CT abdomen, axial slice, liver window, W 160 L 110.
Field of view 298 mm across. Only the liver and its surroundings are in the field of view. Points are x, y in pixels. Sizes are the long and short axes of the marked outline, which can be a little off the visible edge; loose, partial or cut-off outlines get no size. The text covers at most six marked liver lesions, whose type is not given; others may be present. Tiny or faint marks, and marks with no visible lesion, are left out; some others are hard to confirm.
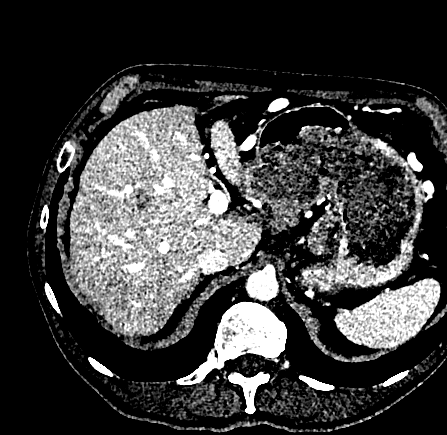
This slice shows a hypoattenuating lesion in the right liver lobe. It is larger on the slices above. It lies at (143, 200).